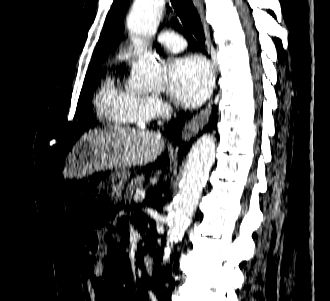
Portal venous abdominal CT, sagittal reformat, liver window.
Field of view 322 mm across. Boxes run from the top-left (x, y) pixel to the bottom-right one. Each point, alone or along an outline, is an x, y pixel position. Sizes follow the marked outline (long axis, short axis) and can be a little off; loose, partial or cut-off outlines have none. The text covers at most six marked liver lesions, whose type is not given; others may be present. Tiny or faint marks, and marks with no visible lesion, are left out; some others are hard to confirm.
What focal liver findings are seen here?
A hypoattenuating lesion is seen in the left lobe, subcapsular.
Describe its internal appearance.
Its attenuation is about 45 HU; the adjacent liver is about 65 HU.
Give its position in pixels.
Location on the image: (80, 158).